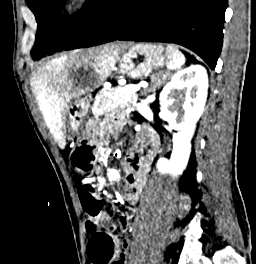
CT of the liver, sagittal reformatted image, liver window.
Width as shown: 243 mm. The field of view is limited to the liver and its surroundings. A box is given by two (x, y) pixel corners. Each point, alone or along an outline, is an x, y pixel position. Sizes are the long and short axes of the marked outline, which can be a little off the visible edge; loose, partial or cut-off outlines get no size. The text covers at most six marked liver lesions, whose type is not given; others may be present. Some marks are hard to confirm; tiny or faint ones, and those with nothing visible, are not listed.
FINDINGS: Hypoattenuating mass in the left hepatic lobe. It is hypoattenuating to the liver parenchyma by about 30 HU (65 versus 95 HU). It is heterogeneous, ranging from about 30 to 100 HU. Position: (78, 75).
Impression: Hypoattenuating mass in the left hepatic lobe.